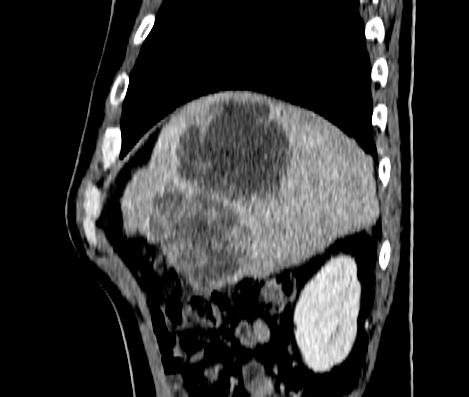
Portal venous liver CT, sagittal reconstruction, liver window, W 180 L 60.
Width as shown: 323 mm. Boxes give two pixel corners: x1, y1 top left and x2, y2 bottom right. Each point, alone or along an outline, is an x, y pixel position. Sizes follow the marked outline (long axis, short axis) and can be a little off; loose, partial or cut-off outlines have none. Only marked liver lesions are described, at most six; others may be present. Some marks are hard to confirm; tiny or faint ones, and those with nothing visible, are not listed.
FINDINGS: This plane shows a large lobulated hypoattenuating mass lesion in the right lobe. Its attenuation is about 35 HU; the adjacent liver is about 80 HU. It enhances only in part, measuring from about 10 to 65 HU. It could be a cluster of lesions or two adjacent lesions that have merged. It lies at (236, 151).
Conclusion: Large lobulated hypoattenuating mass lesion in the right lobe.